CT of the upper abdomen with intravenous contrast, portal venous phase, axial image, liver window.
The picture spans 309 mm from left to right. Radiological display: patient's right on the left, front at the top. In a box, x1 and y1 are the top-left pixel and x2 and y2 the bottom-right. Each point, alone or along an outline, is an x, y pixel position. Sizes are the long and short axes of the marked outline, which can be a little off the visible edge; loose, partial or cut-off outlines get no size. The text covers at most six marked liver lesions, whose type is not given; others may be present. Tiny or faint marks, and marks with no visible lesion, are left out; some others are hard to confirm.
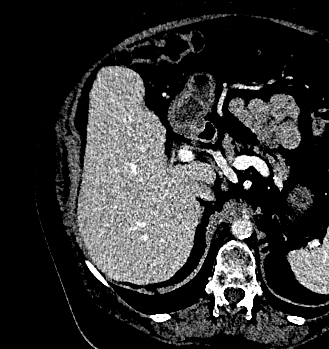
Findings: No marked lesion here. Liver attenuation is about 100 HU.